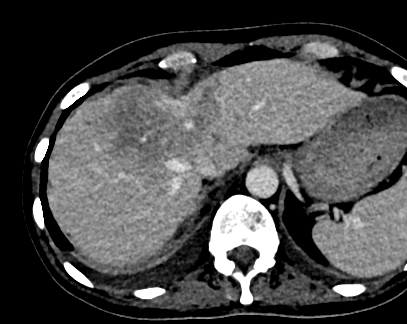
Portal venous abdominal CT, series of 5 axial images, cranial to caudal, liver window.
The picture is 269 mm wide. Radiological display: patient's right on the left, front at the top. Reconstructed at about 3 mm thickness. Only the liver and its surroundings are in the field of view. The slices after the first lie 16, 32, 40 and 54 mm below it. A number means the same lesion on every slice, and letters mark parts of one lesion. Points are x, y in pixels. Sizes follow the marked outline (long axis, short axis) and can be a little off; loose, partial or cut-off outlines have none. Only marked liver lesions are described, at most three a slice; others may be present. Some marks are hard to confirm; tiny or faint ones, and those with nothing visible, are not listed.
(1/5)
(1) A large lobulated hypoattenuating mass lesion is seen mostly in the right hepatic lobe. Its attenuation is about 80 HU; the adjacent liver is about 100 HU. Its outline is notched, as when neighboring lesions touch. Position: (141, 127).
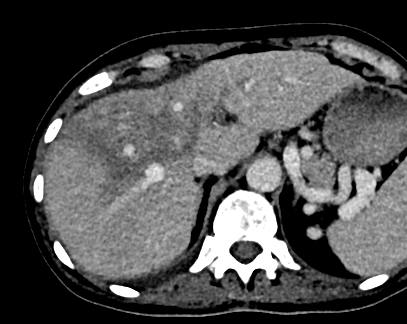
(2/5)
(1) A hypoattenuating mass is seen mainly in the right lobe; it measures about 97 by 62 mm on this slice. It measures about 75 HU against about 95 HU in the liver around it.
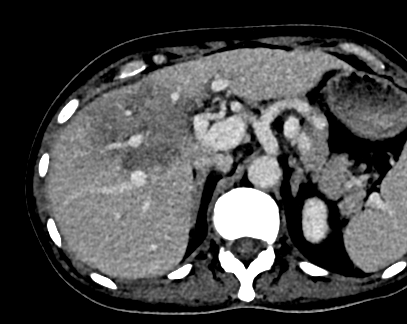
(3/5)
(1) There is a hypoattenuating mass lesion mainly in the right lobe, measuring about 74 by 55 mm. Its attenuation is about 75 HU; the adjacent liver is about 95 HU.
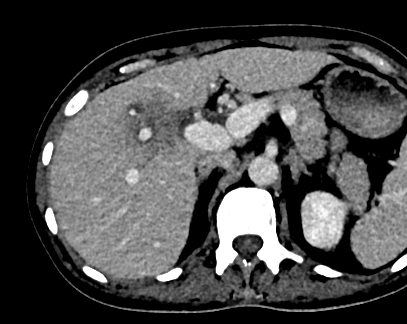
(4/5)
(1) A hypoattenuating mass lesion is seen in the liver. This slice passes near its lower end. It is hypoattenuating to the liver parenchyma by about 25 HU (70 versus 95 HU). It may consist of adjoining lesions. Location on the image: (155, 112).
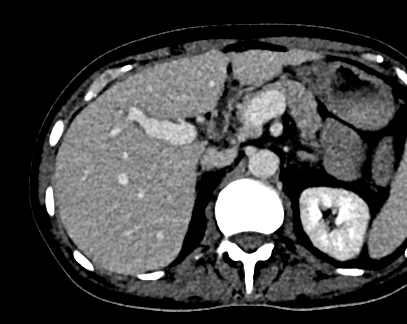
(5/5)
No liver lesion is outlined on this slice. The liver measures about 100 HU.
Summary: One marked liver lesion is seen on these slices in the right lobe.